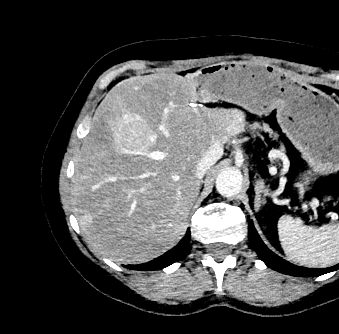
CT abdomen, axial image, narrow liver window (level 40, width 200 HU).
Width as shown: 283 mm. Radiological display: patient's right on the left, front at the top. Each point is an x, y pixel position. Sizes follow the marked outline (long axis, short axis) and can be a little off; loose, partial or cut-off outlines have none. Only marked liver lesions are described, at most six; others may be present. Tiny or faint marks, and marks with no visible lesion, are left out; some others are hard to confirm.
On this image: This slice shows two marked liver lesions. (1) 35 x 30 mm hyperattenuating lesion mostly in the right hepatic lobe, at (132, 133). (2) 8 mm hyperattenuating lesion in the right lobe, at (86, 219). Lesion 2 is too small to characterize. Lesion 1 is hyperattenuating to the liver parenchyma by about 30 HU (95 versus 65 HU).
Impression: Two liver lesions in the right lobe, the largest 3.5 cm on this slice.